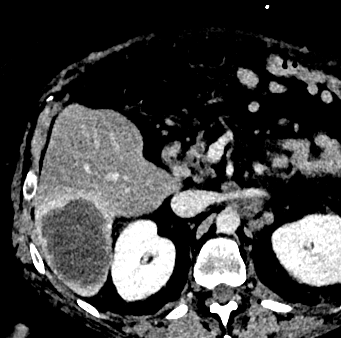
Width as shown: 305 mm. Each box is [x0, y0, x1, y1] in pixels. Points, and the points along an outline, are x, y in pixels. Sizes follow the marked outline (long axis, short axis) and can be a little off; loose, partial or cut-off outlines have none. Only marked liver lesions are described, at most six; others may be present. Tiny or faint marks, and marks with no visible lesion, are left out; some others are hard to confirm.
Liver CT, axial slice, narrow liver window (level 50, width 180 HU).
{"findings": "Oval hypoattenuating lesion in the right lobe, about 77 x 58 mm.", "appearance": "It measures about 20 HU against about 75 HU in the liver around it.", "position": "Its edge follows 75,200 84,200 91,203 101,213 105,221 104,228 111,260 102,279 93,284 81,285 65,279 58,273 48,252 46,239 42,234 43,217 50,211 60,209 69,202.", "impression": "Oval hypoattenuating lesion, 7.7 cm, in the right lobe."}